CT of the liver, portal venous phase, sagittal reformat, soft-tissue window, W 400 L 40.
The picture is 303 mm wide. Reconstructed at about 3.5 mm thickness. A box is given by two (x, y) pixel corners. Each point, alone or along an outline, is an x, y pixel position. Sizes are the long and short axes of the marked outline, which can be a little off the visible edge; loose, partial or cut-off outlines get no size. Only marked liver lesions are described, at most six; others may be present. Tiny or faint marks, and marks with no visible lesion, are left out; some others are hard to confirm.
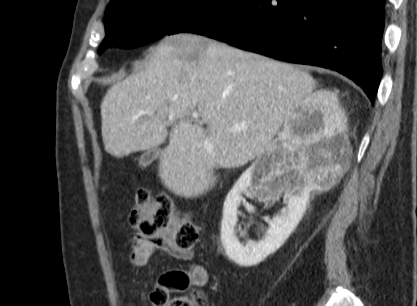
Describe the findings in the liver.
This plane shows two marked areas that join into one lesion outside it. (1a) Oval hypoattenuating part, 28 by 19 mm, mainly in the right lobe, subcapsular, within (168, 37)-(205, 64). (1b) 9 by 7 mm hypoattenuating part in the right liver lobe, within (177, 69)-(186, 80).
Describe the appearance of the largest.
Part 1a's attenuation is about 70 HU; the adjacent liver is about 105 HU.